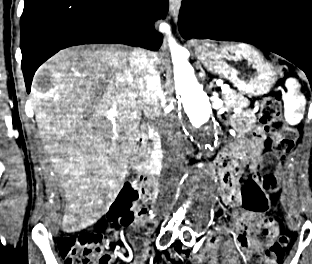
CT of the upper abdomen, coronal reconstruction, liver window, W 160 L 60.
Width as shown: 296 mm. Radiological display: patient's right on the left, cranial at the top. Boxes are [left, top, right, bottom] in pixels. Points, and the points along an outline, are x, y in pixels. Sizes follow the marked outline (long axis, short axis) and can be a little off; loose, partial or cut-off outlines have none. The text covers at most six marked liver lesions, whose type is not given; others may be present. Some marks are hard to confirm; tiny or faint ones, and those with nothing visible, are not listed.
- Findings: There is a hypoattenuating lesion in the right liver lobe, subcapsular, measuring about 2.4 x 1.9 cm.
- Appearance: It measures about 65 HU against about 110 HU in the liver around it.
- Position: Its outline runs through 43,68 46,68 47,70 49,70 54,79 54,85 46,92 39,91 35,85 35,78.
- Impression: Hypoattenuating lesion, 2.4 cm, in the right liver lobe.